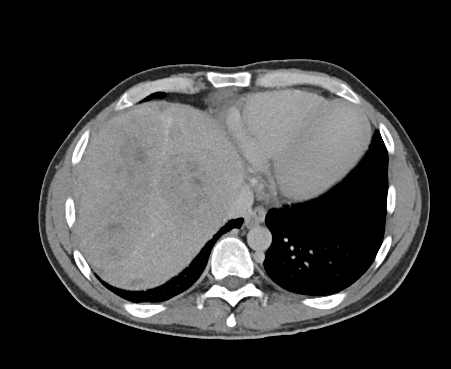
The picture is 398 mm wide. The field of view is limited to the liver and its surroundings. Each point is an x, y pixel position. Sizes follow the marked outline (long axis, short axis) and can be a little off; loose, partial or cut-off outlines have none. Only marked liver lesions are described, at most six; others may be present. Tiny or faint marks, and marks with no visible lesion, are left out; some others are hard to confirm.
CT of the liver, transverse slice, soft-tissue window.
At least two marked liver lesions are seen on this slice. (1) Lobulated heterogeneous lesion, 155 by 118 mm overall, in the liver, at (118, 178). (2) Ovoid hypoattenuating focal lesion, 11 by 8 mm, in the right liver lobe, toward the back, subcapsular, at (135, 283). Lesion 1 could be a cluster of lesions or two adjacent lesions that have merged.